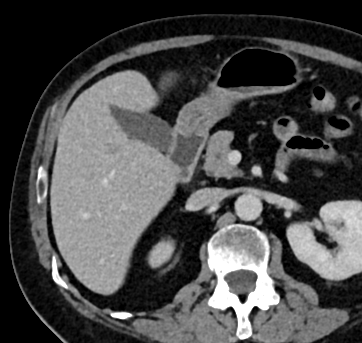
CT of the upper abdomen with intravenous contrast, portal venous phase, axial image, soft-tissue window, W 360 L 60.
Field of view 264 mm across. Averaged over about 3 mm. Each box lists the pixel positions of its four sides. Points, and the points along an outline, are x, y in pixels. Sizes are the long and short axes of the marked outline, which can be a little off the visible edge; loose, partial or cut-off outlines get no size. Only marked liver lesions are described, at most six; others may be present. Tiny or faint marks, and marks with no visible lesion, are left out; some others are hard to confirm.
Hypoattenuating focal lesion in the right lobe, about 1.0 x 0.8 cm. It is hypoattenuating to the liver parenchyma by about 20 HU (85 versus 105 HU). Its edge follows (108, 143) (115, 143) (119, 145) (119, 150) (115, 153) (108, 152).